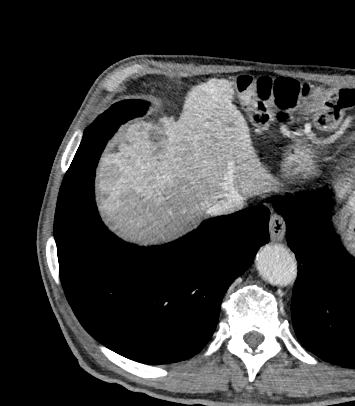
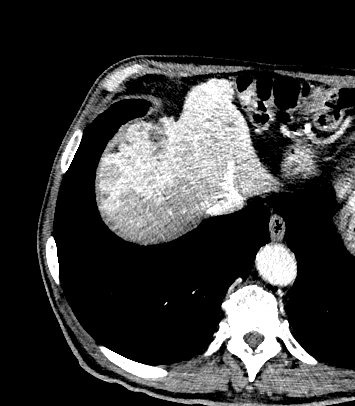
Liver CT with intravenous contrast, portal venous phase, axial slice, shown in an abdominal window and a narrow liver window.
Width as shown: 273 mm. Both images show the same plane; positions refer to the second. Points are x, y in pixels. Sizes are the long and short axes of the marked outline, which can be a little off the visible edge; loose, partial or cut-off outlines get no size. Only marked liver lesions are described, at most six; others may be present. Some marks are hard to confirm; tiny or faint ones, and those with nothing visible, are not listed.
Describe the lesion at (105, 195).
Hypoattenuating lesion in the right hepatic lobe, about 0.5 cm. At this size it is too small to characterize.
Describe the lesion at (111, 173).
Focal lesion in the right hepatic lobe, about 1.5 x 1.4 cm.
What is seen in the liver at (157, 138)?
Hypoattenuating lesion in the liver. This slice passes near its upper end.